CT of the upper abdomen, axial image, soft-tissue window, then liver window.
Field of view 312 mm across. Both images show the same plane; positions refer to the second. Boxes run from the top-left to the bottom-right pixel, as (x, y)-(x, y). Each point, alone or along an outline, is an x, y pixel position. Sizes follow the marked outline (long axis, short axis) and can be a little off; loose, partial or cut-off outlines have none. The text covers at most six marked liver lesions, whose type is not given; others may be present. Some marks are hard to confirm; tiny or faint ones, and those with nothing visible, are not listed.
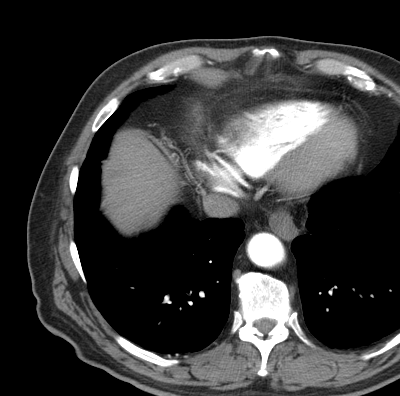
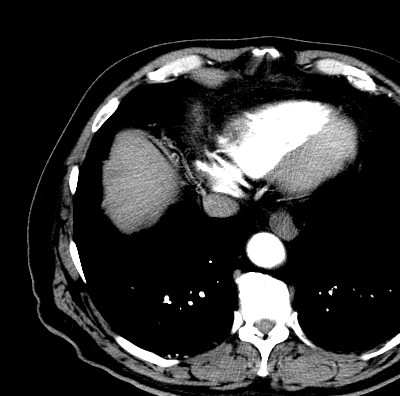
Description: This slice shows a hypoattenuating lesion in the right lobe. This slice passes near its upper end. Its attenuation is about 15 HU; the adjacent liver is about 45 HU. It lies at (147, 220).
Summary: Hypoattenuating lesion in the right lobe on this slice.